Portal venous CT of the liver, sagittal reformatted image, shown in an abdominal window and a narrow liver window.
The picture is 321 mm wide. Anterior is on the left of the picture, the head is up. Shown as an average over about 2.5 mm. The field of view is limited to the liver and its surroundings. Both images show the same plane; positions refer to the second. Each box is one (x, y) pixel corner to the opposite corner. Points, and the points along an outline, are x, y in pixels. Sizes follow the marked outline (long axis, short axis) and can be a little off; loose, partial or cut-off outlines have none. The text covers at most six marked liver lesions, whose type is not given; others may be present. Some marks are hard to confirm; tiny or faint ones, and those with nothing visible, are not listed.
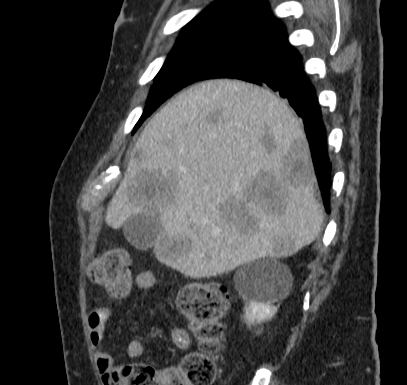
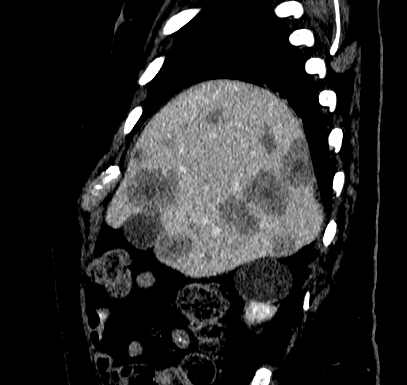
There are seven marked areas on this plane; they are parts of six liver lesions. (1a) Poorly enhancing, hypoattenuating part, 92 by 39 mm overall, in the right liver lobe, outline 295,139 301,139 303,156 310,166 313,180 291,190 282,214 261,214 259,230 252,236 238,237 231,228 220,222 218,205 230,195 239,198 250,177 257,172 277,172. (2) Lobulated poorly enhancing, hypoattenuating mass lesion in the right lobe, toward the front, 55 by 44 mm overall, outline 137,150 143,152 144,157 141,163 143,166 148,167 149,169 160,169 163,171 173,170 178,177 175,202 170,206 162,208 157,216 148,216 147,214 141,213 129,201 124,192 127,181 138,166 133,159 133,153. (3) Poorly enhancing, hypoattenuating lesion, 29 by 23 mm, in the right lobe, outline 163,233 182,234 183,236 189,237 191,240 191,249 188,254 175,261 168,261 160,258 156,249 156,243 158,238. (4) 20 by 16 mm hypoattenuating lesion in the right lobe, posteriorly, outline 276,236 289,236 292,238 295,243 294,249 292,251 286,252 285,254 273,254 272,240. (5) Hypoattenuating lesion, in the right lobe, at (218, 114). Only its margin lies in this plane. (1b) Oval hypoattenuating, poorly enhancing part, 16 by 12 mm, in the right lobe, toward the back, outline 265,133 272,134 276,139 277,147 275,150 269,152 262,145 260,138. Part 1a measures about 60 HU against about 95 HU in the liver around it. It may consist of adjoining lesions.